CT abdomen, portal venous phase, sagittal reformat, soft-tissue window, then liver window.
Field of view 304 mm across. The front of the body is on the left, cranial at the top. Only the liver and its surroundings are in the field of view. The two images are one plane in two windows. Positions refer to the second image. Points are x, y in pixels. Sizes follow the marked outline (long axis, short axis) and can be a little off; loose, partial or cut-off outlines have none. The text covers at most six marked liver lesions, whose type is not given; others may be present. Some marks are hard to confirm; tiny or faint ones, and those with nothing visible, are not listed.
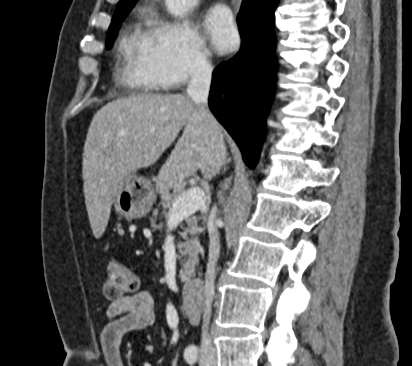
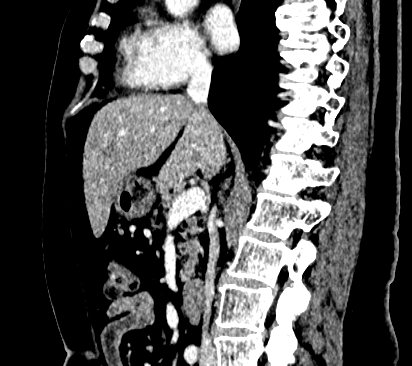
Description: Hypoattenuating lesion in the left hepatic lobe, about 11 x 9 mm. Its attenuation is about 65 HU; the adjacent liver is about 90 HU. Location on the image: (108, 150).
Impression: Hypoattenuating lesion, 1.1 cm, in the left hepatic lobe.